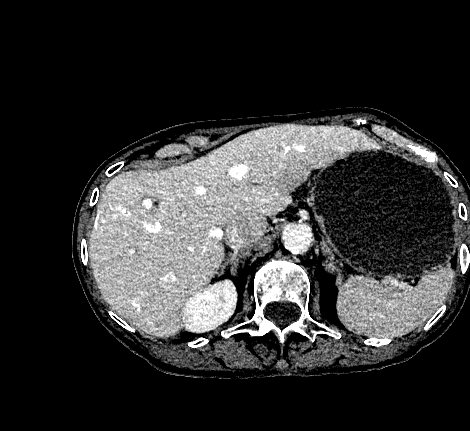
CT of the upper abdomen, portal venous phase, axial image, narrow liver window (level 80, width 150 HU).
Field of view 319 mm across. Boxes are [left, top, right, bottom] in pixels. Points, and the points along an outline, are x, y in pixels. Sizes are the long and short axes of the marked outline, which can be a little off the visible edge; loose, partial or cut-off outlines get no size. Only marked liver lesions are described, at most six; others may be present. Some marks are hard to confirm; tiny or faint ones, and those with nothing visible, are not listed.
On this image: A faintly hypoattenuating lesion is seen in the liver. It is larger on the slices above. Its attenuation is about 95 HU; the adjacent liver is about 110 HU. Location on the image: (291, 175).
Summary: Faintly hypoattenuating lesion in the liver.